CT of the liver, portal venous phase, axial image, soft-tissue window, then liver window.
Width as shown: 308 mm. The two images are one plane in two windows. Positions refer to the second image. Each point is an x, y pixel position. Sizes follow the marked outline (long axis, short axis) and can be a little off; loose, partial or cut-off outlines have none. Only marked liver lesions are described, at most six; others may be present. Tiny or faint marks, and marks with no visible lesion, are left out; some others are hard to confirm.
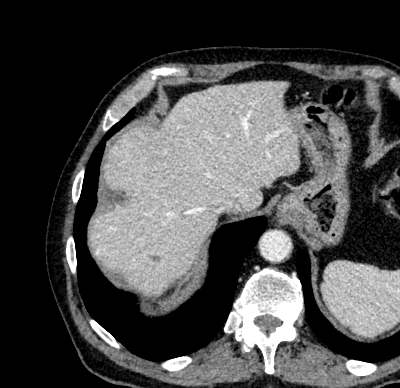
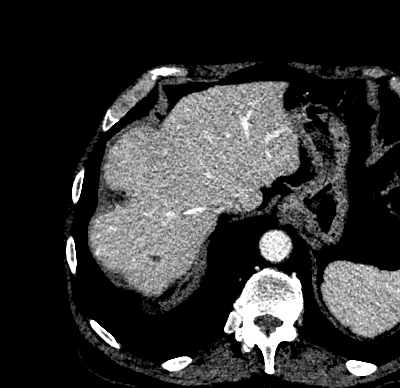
{"findings": "Two marked liver lesions are seen on this slice. (1) Hypoattenuating lesion in the right liver lobe, at (119, 197). (2) Hypoattenuating lesion, 7 x 5 mm, in the right hepatic lobe, toward the back, at (155, 258).", "appearance": "Lesion 1's attenuation is about 35 HU; the adjacent liver is about 120 HU.", "impression": "Multiple liver lesions in the right lobe."}